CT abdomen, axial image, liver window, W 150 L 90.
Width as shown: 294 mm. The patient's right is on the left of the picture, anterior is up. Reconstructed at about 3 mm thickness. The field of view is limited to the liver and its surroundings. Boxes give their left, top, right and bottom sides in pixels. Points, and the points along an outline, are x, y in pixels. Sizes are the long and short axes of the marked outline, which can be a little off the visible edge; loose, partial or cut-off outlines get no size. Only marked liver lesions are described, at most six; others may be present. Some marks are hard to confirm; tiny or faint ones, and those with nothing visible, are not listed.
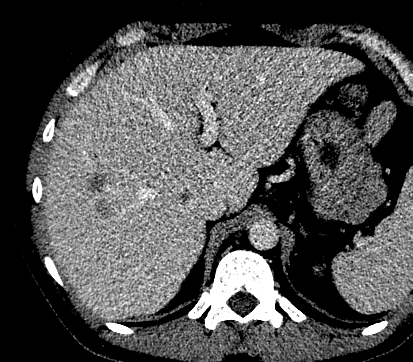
This slice shows at least three marked liver lesions. (1) Hypoattenuating lesion, 14 x 12 mm, in the right liver lobe, within left=87, top=175, right=104, bottom=192. (2) 13 x 9 mm hypoattenuating focal lesion in the right hepatic lobe, within left=97, top=200, right=111, bottom=217. (3) Hypoattenuating focal lesion, 9 mm, in the liver, within left=180, top=191, right=190, bottom=202. Lesion 1 is hypoattenuating to the liver parenchyma by about 35 HU (65 versus 100 HU).